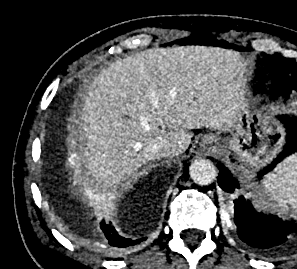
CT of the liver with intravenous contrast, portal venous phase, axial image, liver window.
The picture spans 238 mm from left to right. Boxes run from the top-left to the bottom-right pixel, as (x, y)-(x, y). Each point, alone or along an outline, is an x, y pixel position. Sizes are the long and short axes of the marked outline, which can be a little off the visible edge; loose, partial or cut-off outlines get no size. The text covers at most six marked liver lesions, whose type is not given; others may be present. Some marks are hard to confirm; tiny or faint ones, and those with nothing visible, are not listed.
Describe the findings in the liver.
Hypoattenuating lesion in the liver, about 5 mm. It is too small to characterize.
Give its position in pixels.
It lies within (123, 115)-(128, 118).